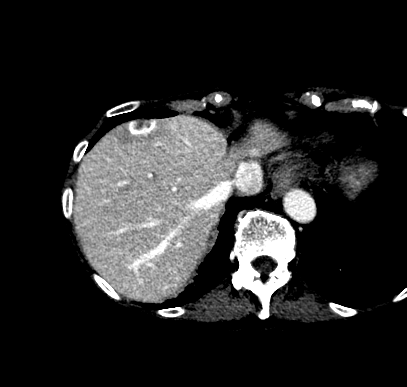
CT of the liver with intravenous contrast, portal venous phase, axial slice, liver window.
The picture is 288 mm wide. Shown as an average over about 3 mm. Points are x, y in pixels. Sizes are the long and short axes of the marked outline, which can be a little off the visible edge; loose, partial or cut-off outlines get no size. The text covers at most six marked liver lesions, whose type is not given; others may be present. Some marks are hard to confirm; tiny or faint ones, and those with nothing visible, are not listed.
An oval hyperattenuating lesion is seen in the right liver lobe, anteriorly; it measures about 20 by 11 mm on this slice. Its attenuation is about 145 HU; the adjacent liver is about 120 HU.